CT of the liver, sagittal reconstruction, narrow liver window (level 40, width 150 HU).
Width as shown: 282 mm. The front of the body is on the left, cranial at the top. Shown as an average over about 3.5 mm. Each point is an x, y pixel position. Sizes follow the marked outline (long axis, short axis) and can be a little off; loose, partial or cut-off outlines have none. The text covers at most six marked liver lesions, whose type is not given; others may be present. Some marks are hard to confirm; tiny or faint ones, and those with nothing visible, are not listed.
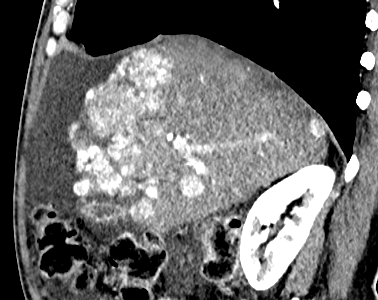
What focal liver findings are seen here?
This plane shows three marked liver lesions. (1) Large lobulated hyperattenuating lesion, in the liver, at (119, 127). (2) 2.0 x 1.7 cm rounded hyperattenuating focal lesion mostly in the right hepatic lobe, at (193, 185). (3) 1.6 x 1.1 cm oval hyperattenuating lesion in the right lobe, toward the back, subcapsular, at (318, 128).
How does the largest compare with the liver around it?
Lesion 1 is hyperattenuating to the liver parenchyma by about 30 HU (75 versus 45 HU). Its attenuation is heterogeneous, from about 30 to 120 HU. It could be a cluster of lesions or two adjacent lesions that have merged.